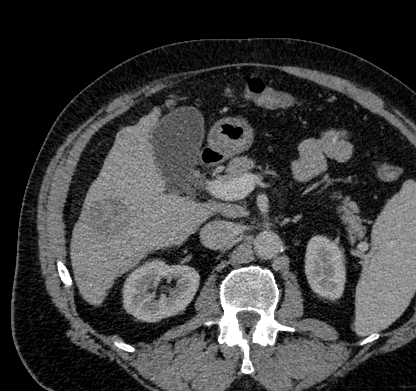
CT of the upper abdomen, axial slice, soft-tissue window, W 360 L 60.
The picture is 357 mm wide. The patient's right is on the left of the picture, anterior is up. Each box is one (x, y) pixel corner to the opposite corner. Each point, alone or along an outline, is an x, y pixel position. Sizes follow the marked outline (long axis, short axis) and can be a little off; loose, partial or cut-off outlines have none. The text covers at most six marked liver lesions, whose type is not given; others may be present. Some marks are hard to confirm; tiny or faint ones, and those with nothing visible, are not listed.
Findings: Hypoattenuating mass lesion in the right hepatic lobe, about 38 x 31 mm. It is hypoattenuating to the liver parenchyma by about 20 HU (50 versus 70 HU). Its outline runs through 102,199 116,199 123,203 127,209 128,222 122,229 116,233 107,235 101,234 93,230 85,222 85,214 87,208 92,202.
Impression: Hypoattenuating mass lesion, 3.8 cm, in the right hepatic lobe.